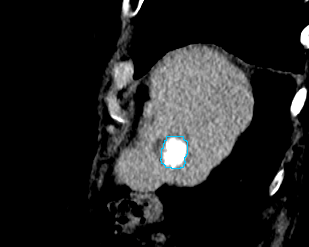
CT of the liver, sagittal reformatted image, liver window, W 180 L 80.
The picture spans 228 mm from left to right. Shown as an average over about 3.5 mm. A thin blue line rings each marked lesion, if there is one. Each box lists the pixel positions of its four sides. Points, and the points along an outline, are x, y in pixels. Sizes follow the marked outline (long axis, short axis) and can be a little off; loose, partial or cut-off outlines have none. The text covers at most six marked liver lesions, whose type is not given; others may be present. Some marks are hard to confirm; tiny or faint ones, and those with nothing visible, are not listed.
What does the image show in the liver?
There is an ovoid markedly hyperattenuating focal lesion in the right liver lobe, measuring about 2.4 x 1.9 cm.
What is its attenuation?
It is heterogeneous. It contains markedly hyperattenuating material (over 300 HU) at (176, 151).